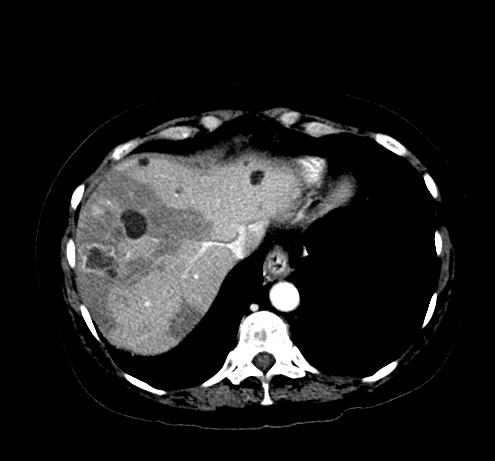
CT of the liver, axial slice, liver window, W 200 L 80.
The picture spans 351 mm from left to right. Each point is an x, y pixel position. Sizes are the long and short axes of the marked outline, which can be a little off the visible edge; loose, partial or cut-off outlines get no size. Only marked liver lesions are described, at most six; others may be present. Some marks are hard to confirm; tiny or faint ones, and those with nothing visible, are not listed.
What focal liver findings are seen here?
This slice shows at least seven marked areas, which belong to at least four liver lesions. (1a) Hypoattenuating part, in the right hepatic lobe, at (132, 224). This slice passes near its upper end. (1b) Oval hypoattenuating part in the right liver lobe, at (97, 259). This slice passes near its upper end. (1c) Hypoattenuating part, in the right liver lobe, at (134, 268). This slice passes near its upper end. (2) Hypoattenuating focal lesion, in the right hepatic lobe, toward the back, at (187, 314). This slice passes near its upper end. (1d) Hypoattenuating part, in the right hepatic lobe, toward the back, at (106, 320). It is larger on the slices below. (3) 1.1 x 1.0 cm rounded hypoattenuating lesion in the left lobe, at (256, 177).
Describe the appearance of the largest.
Part 1a is hypoattenuating to the liver parenchyma by about 65 HU (15 versus 80 HU). It is heterogeneous, ranging from about 5 to 70 HU. Its margin is well defined.